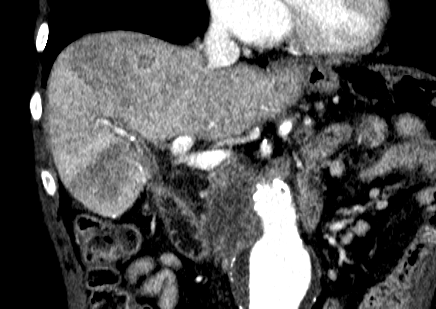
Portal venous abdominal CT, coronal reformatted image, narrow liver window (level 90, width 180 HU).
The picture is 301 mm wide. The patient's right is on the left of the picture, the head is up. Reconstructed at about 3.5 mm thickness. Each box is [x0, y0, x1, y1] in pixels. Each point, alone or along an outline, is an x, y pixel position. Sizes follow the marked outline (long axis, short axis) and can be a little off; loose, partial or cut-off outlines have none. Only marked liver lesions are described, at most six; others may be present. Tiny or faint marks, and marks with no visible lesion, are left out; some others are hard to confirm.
FINDINGS: There is a hypoattenuating mass lesion in the right hepatic lobe. Its attenuation is about 85 HU; the adjacent liver is about 115 HU. Location on the image: (104, 177).
Conclusion: Hypoattenuating mass lesion in the right hepatic lobe.